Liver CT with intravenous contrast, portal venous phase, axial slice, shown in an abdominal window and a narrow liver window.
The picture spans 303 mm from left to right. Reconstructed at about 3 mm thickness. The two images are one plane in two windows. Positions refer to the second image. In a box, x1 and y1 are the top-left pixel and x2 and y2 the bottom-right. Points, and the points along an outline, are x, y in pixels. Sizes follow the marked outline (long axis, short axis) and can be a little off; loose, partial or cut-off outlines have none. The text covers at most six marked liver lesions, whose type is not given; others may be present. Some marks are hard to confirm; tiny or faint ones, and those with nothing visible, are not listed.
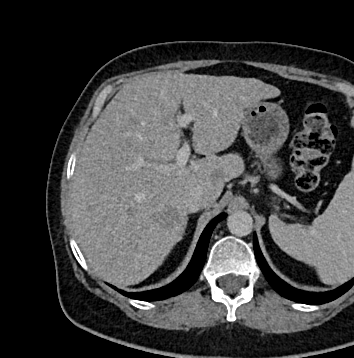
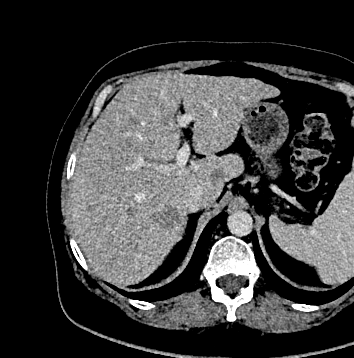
This slice shows at least three marked liver lesions. (1) 24 by 20 mm hypoattenuating lesion in the right lobe, outline 165,206 171,206 175,208 179,215 179,221 170,228 161,226 154,221 152,217 153,214 160,211. (2) 12 by 11 mm rounded poorly enhancing, hypoattenuating lesion in the liver, outline 215,170 222,171 224,176 223,179 218,182 213,182 210,178 211,173. (3) Hypoattenuating lesion, 4 mm, in the right lobe, within x1=127 y1=209 x2=130 y2=213. Lesion 3 is too small to characterize. Lesion 1 is hypoattenuating to the liver parenchyma by about 25 HU (55 versus 80 HU).